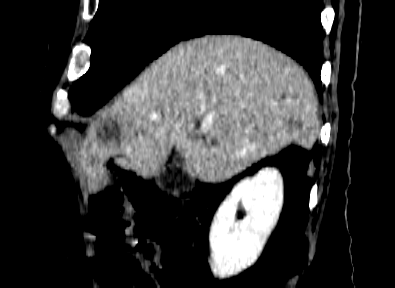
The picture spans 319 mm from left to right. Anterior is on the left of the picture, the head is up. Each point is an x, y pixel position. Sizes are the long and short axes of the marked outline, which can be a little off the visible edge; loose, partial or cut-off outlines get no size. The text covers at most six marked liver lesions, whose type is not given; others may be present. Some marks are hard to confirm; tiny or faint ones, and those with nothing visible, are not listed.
Portal venous CT of the liver, sagittal reconstruction, narrow liver window (level 70, width 150 HU).
Two focal liver lesions are marked on this plane. (1) Poorly enhancing, hypoattenuating lesion, 2.7 x 2.1 cm, in the right liver lobe, anteriorly, at (108, 132). (2) Hypoattenuating focal lesion in the right lobe, toward the back, at (292, 123). This plane passes near its edge. Lesion 1's attenuation is about 40 HU; the adjacent liver is about 80 HU.